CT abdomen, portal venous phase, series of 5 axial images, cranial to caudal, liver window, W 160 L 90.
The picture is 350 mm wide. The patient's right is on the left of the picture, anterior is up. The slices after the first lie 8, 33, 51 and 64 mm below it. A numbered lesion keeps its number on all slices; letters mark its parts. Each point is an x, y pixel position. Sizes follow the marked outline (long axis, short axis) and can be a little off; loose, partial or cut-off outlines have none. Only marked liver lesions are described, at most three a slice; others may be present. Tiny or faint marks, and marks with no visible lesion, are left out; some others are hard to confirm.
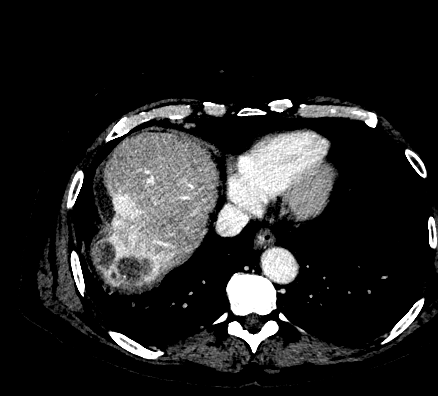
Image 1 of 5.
(1) There is a lobulated hypoattenuating, poorly enhancing lesion in the right liver lobe, toward the back, measuring about 49 x 23 mm overall. It is hypoattenuating to the liver parenchyma by about 65 HU (55 versus 120 HU). It could be a cluster of lesions or two adjacent lesions that have merged.
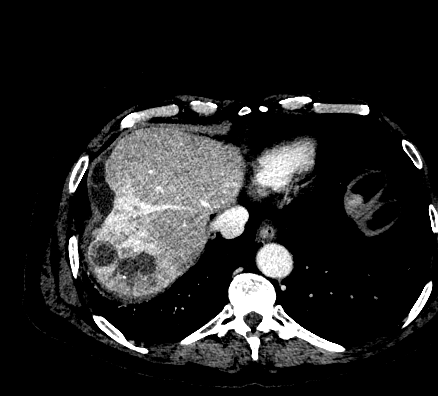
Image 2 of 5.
(1) Lobulated poorly enhancing, hypoattenuating mass in the right hepatic lobe, posteriorly. It measures about 55 HU against about 110 HU in the liver around it. It could be a cluster of lesions or two adjacent lesions that have merged. Location on the image: (139, 270).
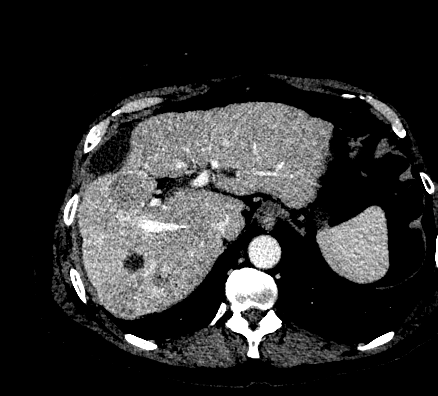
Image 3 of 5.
This slice shows two marked liver lesions. (2) 29 x 28 mm round slightly hypoattenuating focal lesion in the right liver lobe, at (126, 191). (3) Round hypoattenuating focal lesion, in the right lobe, posteriorly, at (134, 262). This slice passes near its upper end. Lesion 2 measures about 90 HU against about 105 HU in the liver around it.
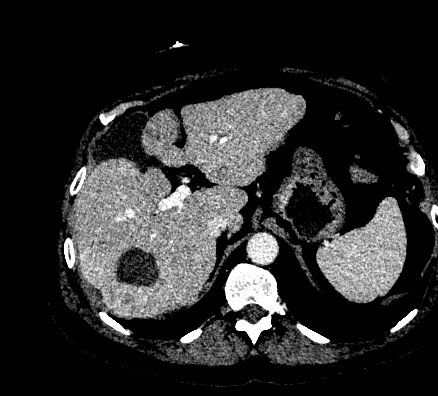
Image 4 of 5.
Two focal liver lesions are marked on this slice. (3) 35 x 31 mm rounded hypoattenuating lesion in the right hepatic lobe, posteriorly, at (135, 266). (4) Faintly hypoattenuating focal lesion in the liver, at (221, 172). Lesion 3 is hypoattenuating to the liver parenchyma by about 75 HU (30 versus 105 HU). Its margin is well defined.
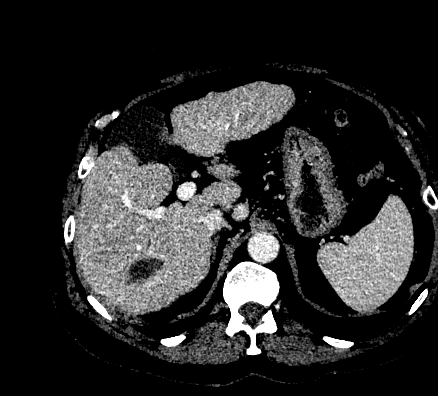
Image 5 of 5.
(3) There is an ovoid hypoattenuating, poorly enhancing lesion in the right lobe, toward the back, measuring about 29 x 17 mm. It is hypoattenuating to the liver parenchyma by about 70 HU (35 versus 105 HU).
Conclusion: Four marked liver lesions are seen on these slices.